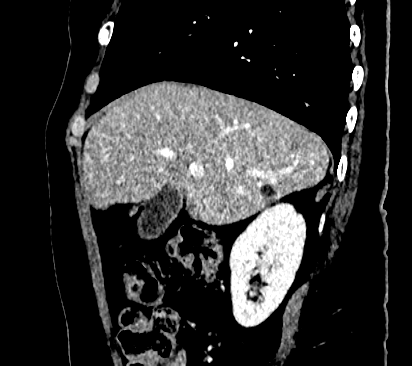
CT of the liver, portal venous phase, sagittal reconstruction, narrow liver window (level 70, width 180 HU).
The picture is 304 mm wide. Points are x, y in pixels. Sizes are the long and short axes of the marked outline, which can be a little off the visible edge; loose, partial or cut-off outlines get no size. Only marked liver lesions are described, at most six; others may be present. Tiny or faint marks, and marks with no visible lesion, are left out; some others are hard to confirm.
FINDINGS: Two focal liver lesions are marked on this plane. (1) Hypoattenuating lesion, 11 x 9 mm, in the right hepatic lobe, toward the back, at (266, 190). (2) Hypoattenuating focal lesion, in the right lobe, toward the back, at (294, 146). Lesion 1's attenuation is about 5 HU; the adjacent liver is about 95 HU. Its margin is well defined.
Summary: Multiple liver lesions in the right lobe.